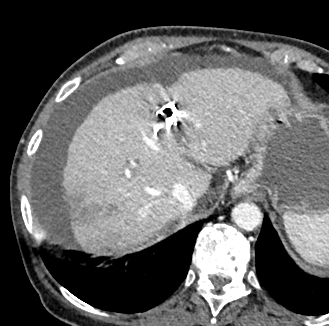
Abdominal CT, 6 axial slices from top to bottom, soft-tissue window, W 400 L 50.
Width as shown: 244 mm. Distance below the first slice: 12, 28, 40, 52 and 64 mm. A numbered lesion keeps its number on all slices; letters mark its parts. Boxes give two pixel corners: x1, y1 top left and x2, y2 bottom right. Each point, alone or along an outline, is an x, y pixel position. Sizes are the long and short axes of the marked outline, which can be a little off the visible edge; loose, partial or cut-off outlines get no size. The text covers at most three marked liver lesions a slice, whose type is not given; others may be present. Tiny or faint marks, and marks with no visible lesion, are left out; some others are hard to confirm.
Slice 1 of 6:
(1) This slice shows a hypoattenuating lesion in the right liver lobe, about 36 x 24 mm overall. Its attenuation is about 80 HU; the adjacent liver is about 120 HU. It may consist of adjoining lesions. It lies within x1=70 y1=193 x2=117 y2=224.
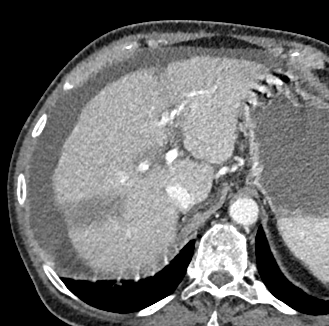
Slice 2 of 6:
(1) Hypoattenuating lesion in the right liver lobe, about 49 x 24 mm. Its attenuation is about 65 HU; the adjacent liver is about 120 HU. It lies within x1=61 y1=192 x2=125 y2=229.
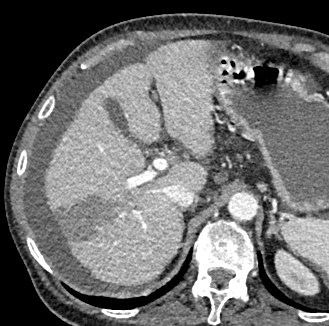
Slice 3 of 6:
(1) This slice shows a hypoattenuating mass lesion in the right liver lobe, about 46 x 31 mm. Its attenuation is about 60 HU; the adjacent liver is about 120 HU. It is well defined. Its bounding box is x1=55 y1=194 x2=115 y2=240.
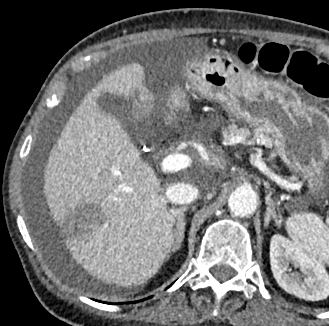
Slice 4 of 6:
(1) Ovoid hypoattenuating lesion in the right lobe, posteriorly, about 34 x 24 mm. It measures about 60 HU against about 115 HU in the liver around it. Its bounding box is x1=61 y1=202 x2=106 y2=237.
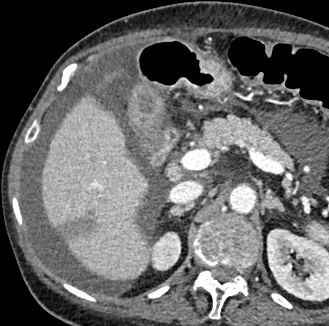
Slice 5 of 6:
(1) This slice shows an oval hypoattenuating lesion in the right liver lobe, posteriorly, about 29 x 16 mm. It measures about 65 HU against about 125 HU in the liver around it. Position: x1=60 y1=211 x2=97 y2=238.
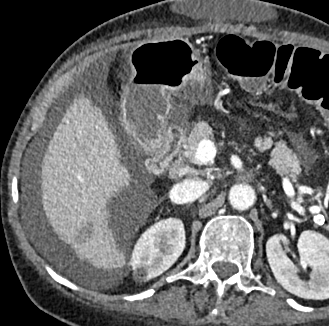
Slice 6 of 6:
(1) A hypoattenuating focal lesion is seen in the right lobe, toward the back. This slice passes near its lower end. It is hypoattenuating to the liver parenchyma by about 45 HU (70 versus 115 HU). Position: (86, 231).
Summary: One liver lesion is marked in the scan in the right lobe. It has a longest axial diameter of 51 mm over all slices, spans 75 mm from top to bottom and holds about 47 mL.